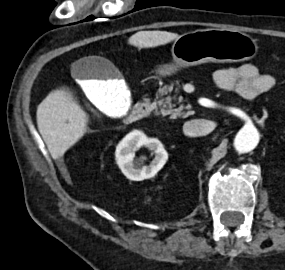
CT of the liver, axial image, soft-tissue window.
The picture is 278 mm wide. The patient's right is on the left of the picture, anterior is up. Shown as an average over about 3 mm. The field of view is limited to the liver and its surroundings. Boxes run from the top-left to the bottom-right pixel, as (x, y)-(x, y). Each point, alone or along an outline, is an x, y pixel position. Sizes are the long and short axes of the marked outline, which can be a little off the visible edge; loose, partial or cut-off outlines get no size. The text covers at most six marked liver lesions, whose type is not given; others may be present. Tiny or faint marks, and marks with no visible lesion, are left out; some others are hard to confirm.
A hypoattenuating focal lesion is seen in the right liver lobe. This slice passes near its upper end. Location on the image: (67, 120).